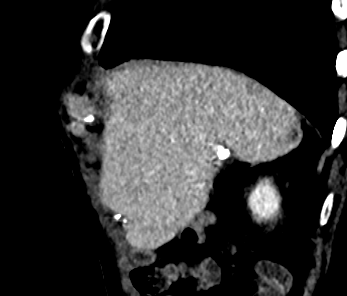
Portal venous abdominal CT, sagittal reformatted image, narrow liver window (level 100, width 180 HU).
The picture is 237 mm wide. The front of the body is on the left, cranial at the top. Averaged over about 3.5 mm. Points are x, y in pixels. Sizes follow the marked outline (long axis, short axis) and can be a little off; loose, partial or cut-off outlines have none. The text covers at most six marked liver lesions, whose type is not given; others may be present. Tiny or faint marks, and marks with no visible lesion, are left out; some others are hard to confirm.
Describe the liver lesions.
This plane shows a rounded hypoattenuating lesion in the right liver lobe, posteriorly, subcapsular, about 10 by 9 mm.
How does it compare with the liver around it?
Its attenuation is about 60 HU; the adjacent liver is about 115 HU.
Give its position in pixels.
Location on the image: (294, 134).